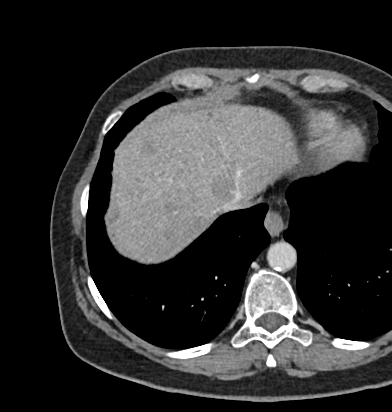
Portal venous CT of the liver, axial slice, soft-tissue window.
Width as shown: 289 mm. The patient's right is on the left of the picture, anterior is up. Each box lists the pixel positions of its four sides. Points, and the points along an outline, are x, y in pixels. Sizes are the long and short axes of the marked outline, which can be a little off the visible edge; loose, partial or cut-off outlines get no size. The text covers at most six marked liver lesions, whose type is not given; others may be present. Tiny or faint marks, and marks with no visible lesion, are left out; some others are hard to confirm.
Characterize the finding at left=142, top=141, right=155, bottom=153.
Rounded hypoattenuating focal lesion in the right lobe, anteriorly, about 10 by 9 mm. Its attenuation is about 70 HU; the adjacent liver is about 95 HU.
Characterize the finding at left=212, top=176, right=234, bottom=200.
Hypoattenuating lesion in the liver, about 19 by 18 mm. It is hypoattenuating to the liver parenchyma by about 25 HU (75 versus 100 HU).